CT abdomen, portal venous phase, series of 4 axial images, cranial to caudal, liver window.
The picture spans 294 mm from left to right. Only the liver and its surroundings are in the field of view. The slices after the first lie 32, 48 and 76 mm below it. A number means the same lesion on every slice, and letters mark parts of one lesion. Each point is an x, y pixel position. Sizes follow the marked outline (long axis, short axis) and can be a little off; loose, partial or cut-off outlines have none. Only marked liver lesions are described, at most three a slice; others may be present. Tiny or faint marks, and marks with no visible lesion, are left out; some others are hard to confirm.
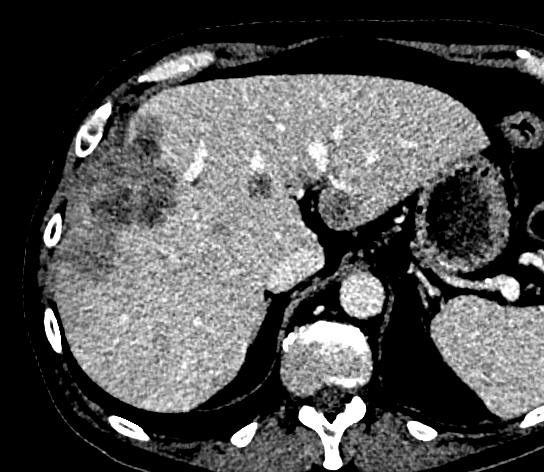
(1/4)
This slice shows at least four marked liver lesions. (1) Lobulated hypoattenuating mass lesion, 9.5 x 5.5 cm overall, in the right liver lobe, at (127, 184). (2) 2.3 x 2.0 cm hypoattenuating lesion mostly in the left hepatic lobe, abutting the liver capsule, at (340, 209). (3) Round poorly enhancing, hypoattenuating focal lesion, 1.3 x 1.2 cm, in the liver, at (260, 185). Lesion 1's attenuation is about 65 HU; the adjacent liver is about 100 HU. It may consist of adjoining lesions.
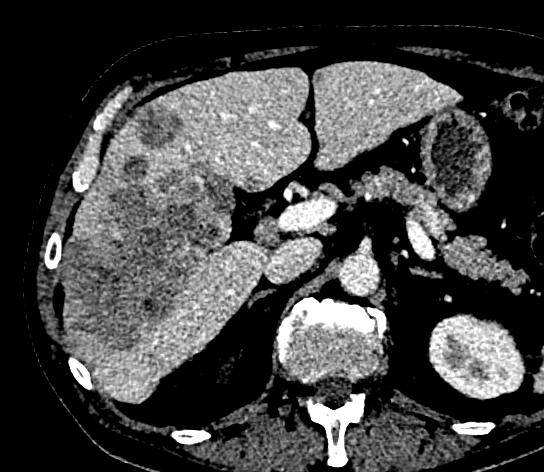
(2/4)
One marked liver lesion appears as at least two separate parts on this slice. (1a) 11.7 x 6.6 cm hypoattenuating part in the right liver lobe, at (121, 282). (1b) 2.5 x 2.4 cm hypoattenuating part mainly in the right lobe, at (156, 126). Part 1a's attenuation is about 70 HU; the adjacent liver is about 100 HU.
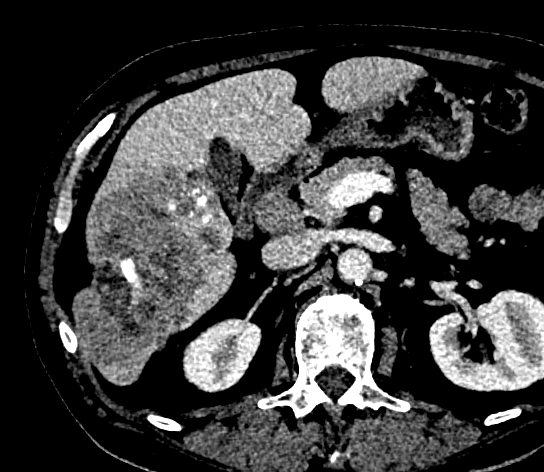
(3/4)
(1) There is a hypoattenuating lesion in the right lobe, subcapsular, measuring about 12.1 x 7.2 cm. It is hypoattenuating to the liver parenchyma by about 30 HU (70 versus 100 HU). Its attenuation is heterogeneous, from about 35 to 105 HU.
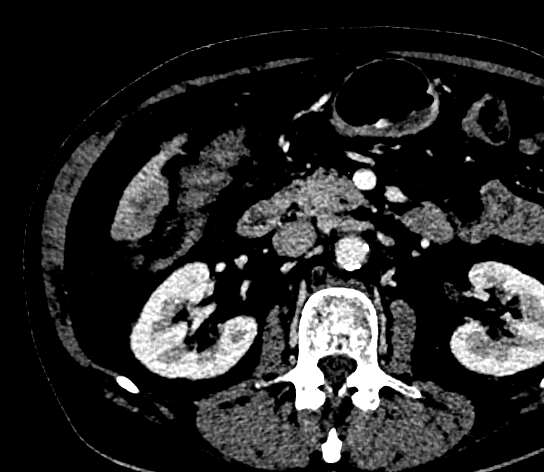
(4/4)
(1) This slice shows an oval hypoattenuating lesion in the right hepatic lobe. This slice passes near its lower end. It is hypoattenuating to the liver parenchyma by about 25 HU (65 versus 90 HU). It lies at (142, 208).
IMPRESSION: Four marked liver lesions are seen on these slices in both lobes. The largest is 10.9 x 14.4 x 10.1 cm in extent (transverse x anteroposterior x craniocaudal), about 380 mL.